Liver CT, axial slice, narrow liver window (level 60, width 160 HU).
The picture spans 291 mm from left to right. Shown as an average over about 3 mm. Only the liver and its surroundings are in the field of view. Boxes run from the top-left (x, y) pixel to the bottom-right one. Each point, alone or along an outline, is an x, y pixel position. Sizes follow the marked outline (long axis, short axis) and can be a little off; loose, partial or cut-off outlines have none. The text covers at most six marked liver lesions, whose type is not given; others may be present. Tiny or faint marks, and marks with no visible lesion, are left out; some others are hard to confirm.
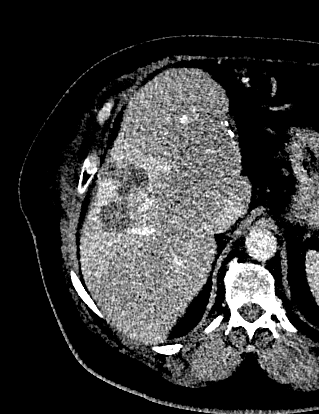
Description: A hypoattenuating mass is seen in the right liver lobe; it measures about 66 by 39 mm overall on this slice. It is hypoattenuating to the liver parenchyma by about 40 HU (45 versus 85 HU). It may consist of adjoining lesions. Its outline runs through 108,165 118,167 132,166 142,169 147,176 147,184 127,197 130,206 131,223 121,231 103,229 98,218 98,213 102,206 119,198 113,182 100,177 101,171.
Summary: Hypoattenuating mass in the right liver lobe, 6.6 cm on this slice.